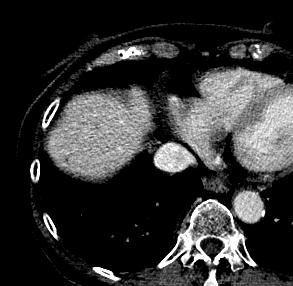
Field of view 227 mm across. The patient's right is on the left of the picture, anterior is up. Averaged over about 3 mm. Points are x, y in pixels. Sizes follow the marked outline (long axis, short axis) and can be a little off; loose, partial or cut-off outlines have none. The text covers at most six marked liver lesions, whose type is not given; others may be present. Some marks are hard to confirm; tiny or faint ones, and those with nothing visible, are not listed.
CT of the liver, portal venous phase, axial slice, liver window, W 180 L 100.
FINDINGS: This slice shows a hypoattenuating lesion in the right hepatic lobe, about 4 mm. It is too small to characterize. It lies at (66, 159).
IMPRESSION: Hypoattenuating lesion in the right hepatic lobe, up to 4 mm here.